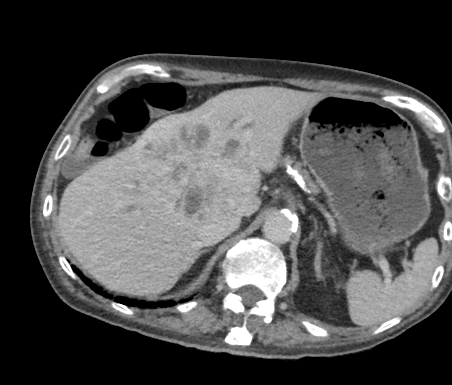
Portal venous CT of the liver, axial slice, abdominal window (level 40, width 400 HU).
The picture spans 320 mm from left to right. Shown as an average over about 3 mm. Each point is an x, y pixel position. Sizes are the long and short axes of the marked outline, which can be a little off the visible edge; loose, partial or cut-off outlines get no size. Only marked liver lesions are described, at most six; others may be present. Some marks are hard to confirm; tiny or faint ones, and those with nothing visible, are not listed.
Findings: There is a large lobulated hypoattenuating lesion in the liver. Its attenuation is about 90 HU; the adjacent liver is about 110 HU. It enhances only in part, measuring from about 35 to 120 HU. It may consist of adjoining lesions. Location on the image: (203, 163).
Impression: Large lobulated hypoattenuating lesion in the liver.